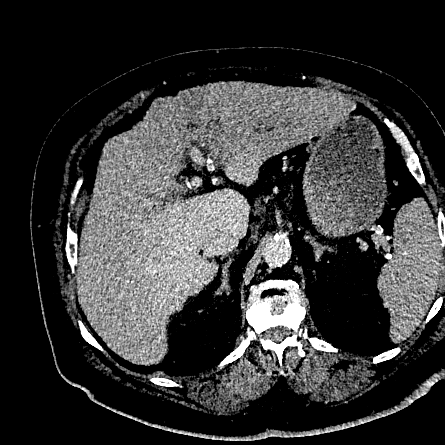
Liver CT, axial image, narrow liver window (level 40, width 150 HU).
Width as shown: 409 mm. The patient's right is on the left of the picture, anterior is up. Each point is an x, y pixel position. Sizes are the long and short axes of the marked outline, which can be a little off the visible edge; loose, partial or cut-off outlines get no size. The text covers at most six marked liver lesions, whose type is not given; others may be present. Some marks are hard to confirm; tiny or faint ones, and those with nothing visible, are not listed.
FINDINGS: Two marked liver lesions are seen on this slice. (1) Round lesion, 22 by 22 mm, in the liver, at (192, 101). (2) Focal lesion in the liver, at (192, 125).
IMPRESSION: Multiple liver lesions.